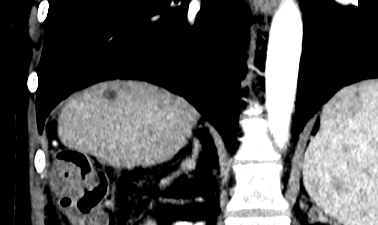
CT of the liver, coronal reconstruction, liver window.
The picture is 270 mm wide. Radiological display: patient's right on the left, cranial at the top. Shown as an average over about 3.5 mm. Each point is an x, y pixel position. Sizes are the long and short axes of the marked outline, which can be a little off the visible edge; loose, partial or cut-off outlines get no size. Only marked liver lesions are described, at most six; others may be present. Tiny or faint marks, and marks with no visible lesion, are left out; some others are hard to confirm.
{"findings": "There is a hypoattenuating focal lesion in the right hepatic lobe, measuring about 11 x 9 mm.", "appearance": "It measures about 20 HU against about 70 HU in the liver around it.", "position": "(109, 94).", "impression": "Hypoattenuating focal lesion in the right hepatic lobe, 1.1 cm on this plane."}